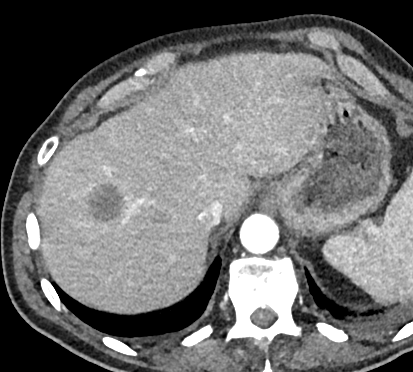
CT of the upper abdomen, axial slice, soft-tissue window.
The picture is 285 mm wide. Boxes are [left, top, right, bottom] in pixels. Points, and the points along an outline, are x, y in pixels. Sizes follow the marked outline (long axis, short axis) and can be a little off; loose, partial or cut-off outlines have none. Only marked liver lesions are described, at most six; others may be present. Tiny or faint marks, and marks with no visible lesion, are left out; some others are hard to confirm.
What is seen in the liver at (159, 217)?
Hypoattenuating focal lesion in the right liver lobe. This slice passes near its lower end. It is hypoattenuating to the liver parenchyma by about 30 HU (75 versus 105 HU).
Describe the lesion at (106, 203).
Round hypoattenuating focal lesion in the right hepatic lobe, about 2.7 x 2.5 cm. It measures about 45 HU against about 115 HU in the liver around it.